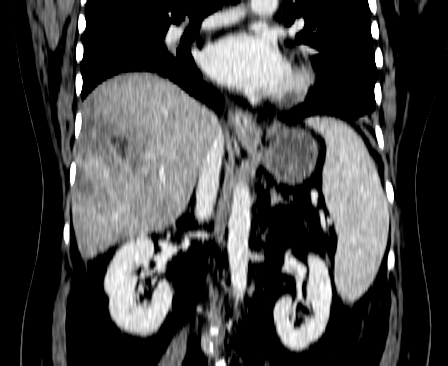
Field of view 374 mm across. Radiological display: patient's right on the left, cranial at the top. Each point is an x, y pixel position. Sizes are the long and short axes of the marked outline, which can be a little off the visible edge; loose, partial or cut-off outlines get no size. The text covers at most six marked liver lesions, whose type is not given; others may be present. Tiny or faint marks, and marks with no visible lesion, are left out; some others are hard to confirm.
CT of the upper abdomen with intravenous contrast, portal venous phase, coronal reformatted image, narrow liver window (level 60, width 180 HU).
- Findings: One marked liver lesion appears as two separate parts on this plane. (1a) Lobulated faintly hypoattenuating part in the right liver lobe, at (128, 146). (1b) Hypoattenuating part, in the right liver lobe, at (83, 187).
- Appearance: Part 1a measures about 60 HU against about 75 HU in the liver around it. It is partially enhancing, ranging from about 20 to 75 HU. It may consist of adjoining lesions.